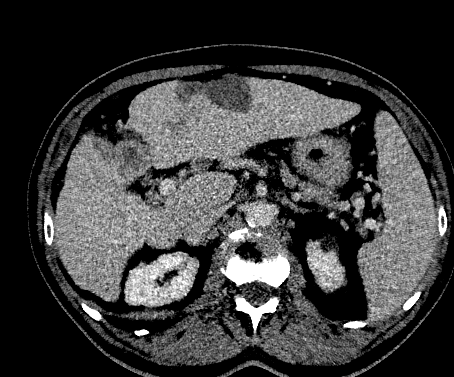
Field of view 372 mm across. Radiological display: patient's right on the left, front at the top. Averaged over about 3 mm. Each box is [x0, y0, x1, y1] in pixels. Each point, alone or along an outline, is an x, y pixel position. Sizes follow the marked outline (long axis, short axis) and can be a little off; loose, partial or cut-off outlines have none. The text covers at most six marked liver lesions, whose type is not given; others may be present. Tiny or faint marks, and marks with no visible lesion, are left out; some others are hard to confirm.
CT of the upper abdomen with intravenous contrast, portal venous phase, axial slice, liver window.
- Findings: One marked liver lesion appears as two separate parts on this slice. (1a) Lobulated hypoattenuating, poorly enhancing part mostly in the left hepatic lobe, subcapsular, 63 x 29 mm overall, outline 225,74 237,75 241,77 248,85 251,100 249,107 245,111 220,107 212,103 205,96 198,96 187,102 181,101 177,96 176,88 180,83 189,81 203,82. (1b) Lobulated hypoattenuating part in the right lobe, at (129, 157).
- Appearance: Part 1a's attenuation is about 50 HU; the adjacent liver is about 105 HU. Its outline is notched, as when neighboring lesions touch.